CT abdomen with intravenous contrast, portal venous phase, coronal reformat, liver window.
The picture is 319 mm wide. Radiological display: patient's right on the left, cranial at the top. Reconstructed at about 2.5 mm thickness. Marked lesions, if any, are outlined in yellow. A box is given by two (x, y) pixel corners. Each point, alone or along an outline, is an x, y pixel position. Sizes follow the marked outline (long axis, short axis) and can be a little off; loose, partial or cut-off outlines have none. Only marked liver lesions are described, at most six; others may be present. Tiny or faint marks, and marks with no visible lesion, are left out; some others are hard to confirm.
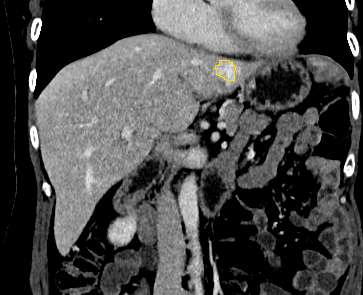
Description: There is a hyperattenuating lesion in the left liver lobe, measuring about 2.0 x 1.6 cm. It measures about 155 HU against about 110 HU in the liver around it.
Conclusion: Hyperattenuating lesion in the left liver lobe, 2.0 cm on this plane.